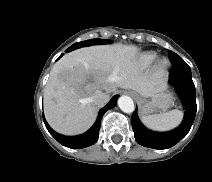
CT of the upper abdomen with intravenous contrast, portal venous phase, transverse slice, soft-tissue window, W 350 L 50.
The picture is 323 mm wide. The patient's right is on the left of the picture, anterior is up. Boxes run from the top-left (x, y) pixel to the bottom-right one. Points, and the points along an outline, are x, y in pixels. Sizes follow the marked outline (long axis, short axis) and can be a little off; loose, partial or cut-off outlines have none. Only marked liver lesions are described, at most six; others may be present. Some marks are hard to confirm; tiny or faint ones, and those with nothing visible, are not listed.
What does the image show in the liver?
At least two marked liver lesions are seen on this slice. (1) Large lobulated hypoattenuating lesion, in the liver, at (83, 81). (2) Hypoattenuating focal lesion, 10 by 8 mm, in the right liver lobe, within (52, 97) to (57, 102).
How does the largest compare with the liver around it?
Lesion 1 measures about 85 HU against about 115 HU in the liver around it. It may consist of adjoining lesions.